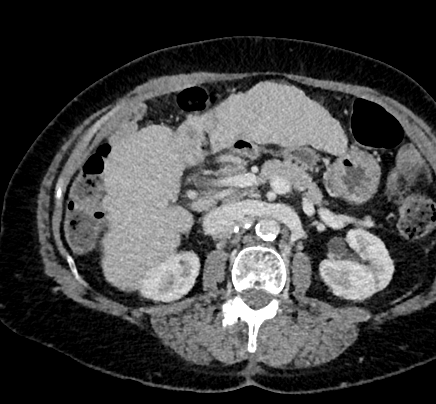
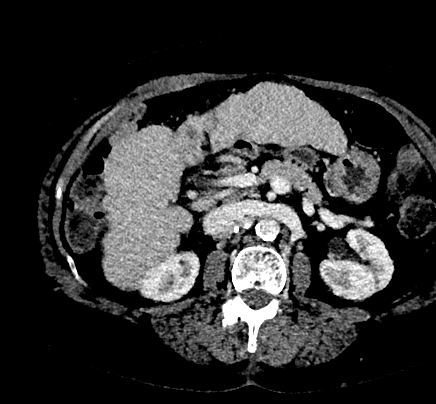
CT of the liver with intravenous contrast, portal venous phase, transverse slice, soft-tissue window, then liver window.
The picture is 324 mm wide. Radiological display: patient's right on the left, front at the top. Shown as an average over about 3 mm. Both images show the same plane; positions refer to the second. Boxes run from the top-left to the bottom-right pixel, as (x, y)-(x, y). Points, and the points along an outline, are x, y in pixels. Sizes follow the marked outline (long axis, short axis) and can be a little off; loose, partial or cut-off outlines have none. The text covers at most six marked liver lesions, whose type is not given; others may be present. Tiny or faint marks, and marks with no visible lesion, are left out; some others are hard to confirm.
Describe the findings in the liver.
This slice shows a hypoattenuating focal lesion in the liver, about 10 x 8 mm.
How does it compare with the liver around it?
It measures about 60 HU against about 100 HU in the liver around it.
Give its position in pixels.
Its outline runs through (189, 127) (197, 132) (197, 136) (195, 139) (191, 139) (187, 135) (187, 129).